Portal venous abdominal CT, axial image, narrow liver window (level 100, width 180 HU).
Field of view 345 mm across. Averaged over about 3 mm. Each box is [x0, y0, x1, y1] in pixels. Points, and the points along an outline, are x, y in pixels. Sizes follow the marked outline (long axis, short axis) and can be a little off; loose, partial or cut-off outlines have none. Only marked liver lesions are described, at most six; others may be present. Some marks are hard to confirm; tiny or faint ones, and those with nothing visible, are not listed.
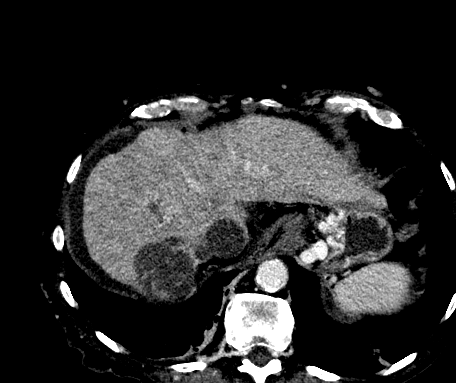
FINDINGS: This slice shows three marked areas that join into one lesion outside it. (1a) Poorly enhancing, hypoattenuating part, 49 x 40 mm, in the right lobe, posteriorly, outline 173,240 176,241 175,246 178,249 188,252 193,260 191,285 186,292 178,295 169,294 157,290 151,286 145,285 141,281 134,265 135,256 139,249 143,246 148,244 170,242. (1b) 30 x 28 mm rounded poorly enhancing, hypoattenuating part in the liver, abutting the liver capsule, outline 223,219 230,219 235,221 240,226 243,234 243,242 240,250 228,257 222,257 215,254 209,249 207,245 208,231. (1c) Hypoattenuating part, in the liver, at (200, 253). Part 1a is hypoattenuating to the liver parenchyma by about 50 HU (50 versus 100 HU).